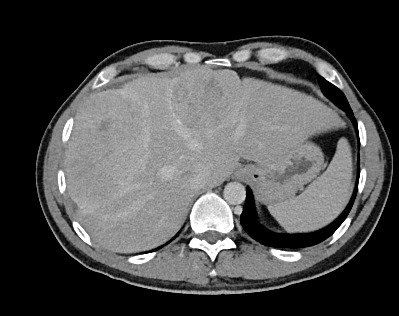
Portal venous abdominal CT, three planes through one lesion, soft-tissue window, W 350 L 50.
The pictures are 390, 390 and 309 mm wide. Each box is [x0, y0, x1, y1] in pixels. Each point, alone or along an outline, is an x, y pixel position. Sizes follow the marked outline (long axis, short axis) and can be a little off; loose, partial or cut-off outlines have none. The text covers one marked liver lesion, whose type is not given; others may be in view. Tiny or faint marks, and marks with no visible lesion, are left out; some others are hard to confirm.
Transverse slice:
Faintly hypoattenuating lesion mainly in the left lobe, about 7.1 x 5.8 cm. It measures about 80 HU against about 90 HU in the liver around it. Its edge follows 193,73 202,73 205,75 232,75 238,83 237,96 228,105 225,116 216,128 210,134 205,136 192,135 185,129 182,123 182,119 176,111 173,99 174,84 177,81.
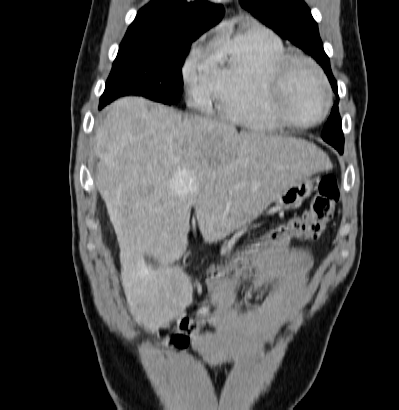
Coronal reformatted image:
It lies at (200, 145).
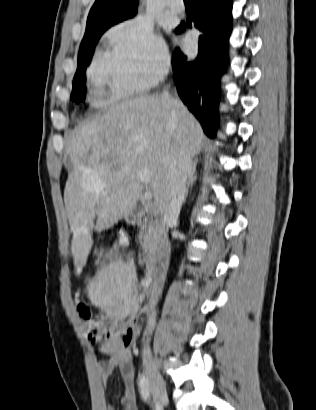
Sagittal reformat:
It lies at (102, 147).
Conclusion: Faintly hypoattenuating lesion mainly in the left lobe.